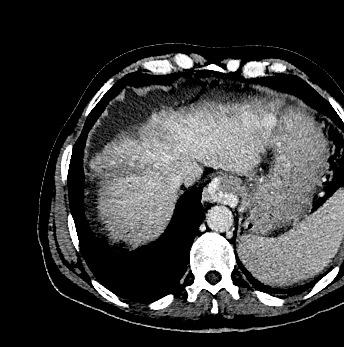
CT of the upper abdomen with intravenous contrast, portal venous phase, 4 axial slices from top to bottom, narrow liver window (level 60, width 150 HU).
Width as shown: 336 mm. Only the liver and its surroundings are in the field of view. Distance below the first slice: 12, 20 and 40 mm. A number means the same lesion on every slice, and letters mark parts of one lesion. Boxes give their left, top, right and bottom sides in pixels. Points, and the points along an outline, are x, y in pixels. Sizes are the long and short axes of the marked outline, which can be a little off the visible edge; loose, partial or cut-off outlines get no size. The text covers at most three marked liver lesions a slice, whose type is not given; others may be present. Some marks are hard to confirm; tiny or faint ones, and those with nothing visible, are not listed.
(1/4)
(1) There is a hypoattenuating focal lesion in the liver. Position: (134, 134).
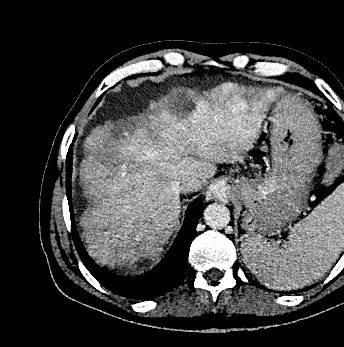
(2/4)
Two focal liver lesions are marked on this slice. (2) 3.1 x 2.9 cm hypoattenuating, poorly enhancing mass in the left liver lobe, within left=165, top=90, right=195, bottom=119. (3) Hypoattenuating lesion, in the right liver lobe, at (117, 134). Lesion 2 measures about 45 HU against about 85 HU in the liver around it.
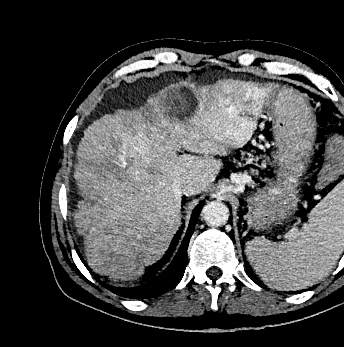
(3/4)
(2) A round poorly enhancing, hypoattenuating lesion is seen in the left lobe; it measures about 3.7 x 3.7 cm on this slice. It is hypoattenuating to the liver parenchyma by about 40 HU (35 versus 75 HU). Position: left=160, top=86, right=197, bottom=121.
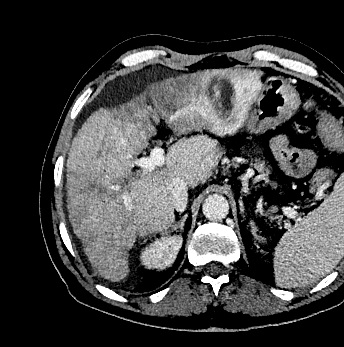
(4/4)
Two marked liver lesions are seen on this slice. (4) 4.0 x 2.7 cm ovoid hypoattenuating mass in the left lobe, within left=207, top=77, right=234, bottom=116. (2) Slightly hypoattenuating lesion, mainly in the left lobe, at (170, 103). Lesion 4 measures about 30 HU against about 85 HU in the liver around it.
Impression: These slices show four marked liver lesions in both lobes.